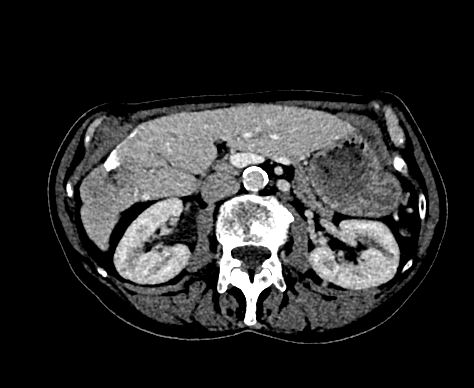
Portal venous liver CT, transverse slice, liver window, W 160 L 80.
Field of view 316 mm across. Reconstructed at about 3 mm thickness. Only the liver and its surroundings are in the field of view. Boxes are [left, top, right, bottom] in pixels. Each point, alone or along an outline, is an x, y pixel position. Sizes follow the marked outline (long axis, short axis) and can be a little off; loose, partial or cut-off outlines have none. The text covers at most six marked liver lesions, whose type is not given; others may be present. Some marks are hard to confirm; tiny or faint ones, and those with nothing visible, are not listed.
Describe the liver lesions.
There is a heterogeneous mass in the right hepatic lobe.
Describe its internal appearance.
Its attenuation is heterogeneous, from about 45 to 145 HU. It contains markedly hyperattenuating material (over 300 HU) at (110, 164).
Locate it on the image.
It lies at (118, 176).